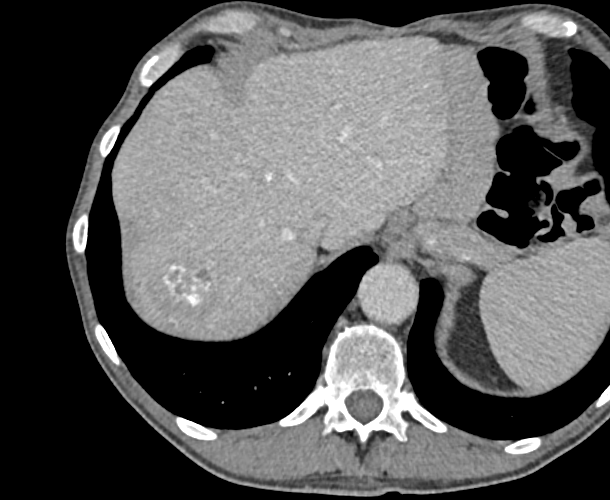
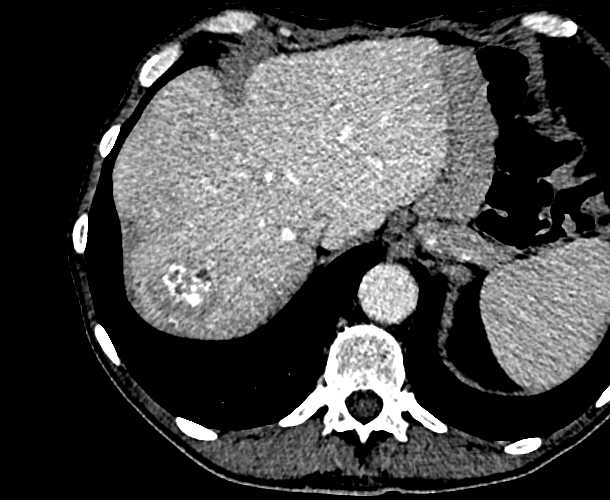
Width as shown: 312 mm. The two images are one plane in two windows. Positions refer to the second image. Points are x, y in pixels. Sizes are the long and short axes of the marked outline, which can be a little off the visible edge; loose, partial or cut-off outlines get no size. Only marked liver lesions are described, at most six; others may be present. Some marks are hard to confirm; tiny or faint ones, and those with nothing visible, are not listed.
CT abdomen with intravenous contrast, portal venous phase, axial image, shown in an abdominal window and a narrow liver window.
FINDINGS: This slice shows a rounded heterogeneous lesion in the right hepatic lobe, about 25 by 24 mm. It is heterogeneous, ranging from about 60 to 195 HU.
IMPRESSION: Rounded heterogeneous lesion, 2.5 cm, in the right hepatic lobe.